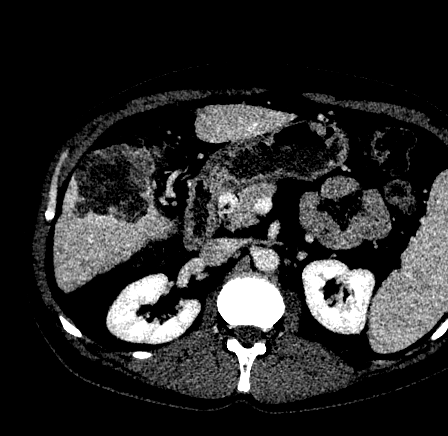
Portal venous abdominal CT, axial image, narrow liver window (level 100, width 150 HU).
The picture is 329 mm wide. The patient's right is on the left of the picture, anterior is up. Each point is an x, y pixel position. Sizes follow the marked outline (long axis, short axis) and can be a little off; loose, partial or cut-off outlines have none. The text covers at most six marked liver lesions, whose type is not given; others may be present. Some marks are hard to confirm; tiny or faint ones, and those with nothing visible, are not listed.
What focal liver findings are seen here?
A hypoattenuating lesion is seen mainly in the right lobe; it measures about 69 by 60 mm on this slice.
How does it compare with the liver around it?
It measures about 40 HU against about 115 HU in the liver around it. It enhances only in part.